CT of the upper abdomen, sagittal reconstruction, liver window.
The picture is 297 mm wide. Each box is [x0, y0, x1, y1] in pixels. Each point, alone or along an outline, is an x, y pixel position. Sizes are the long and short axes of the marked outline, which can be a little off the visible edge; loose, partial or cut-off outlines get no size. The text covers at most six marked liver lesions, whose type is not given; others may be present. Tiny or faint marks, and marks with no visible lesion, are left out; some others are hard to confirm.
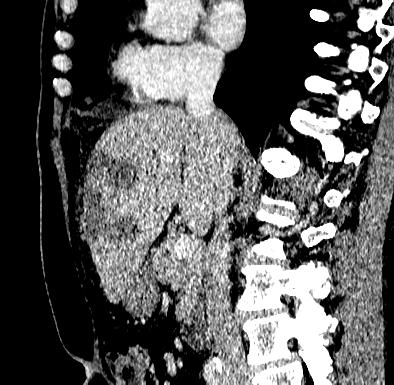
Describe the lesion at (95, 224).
Lobulated hypoattenuating lesion in the left liver lobe, subcapsular. Its attenuation is about 45 HU; the adjacent liver is about 80 HU. It is heterogeneous, ranging from about 5 to 75 HU. Its outline is notched, as when neighboring lesions touch.
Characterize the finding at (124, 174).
Lobulated hypoattenuating mass in the left lobe, about 37 by 23 mm overall. It is hypoattenuating to the liver parenchyma by about 40 HU (40 versus 80 HU). Its outline is notched, as when neighboring lesions touch.